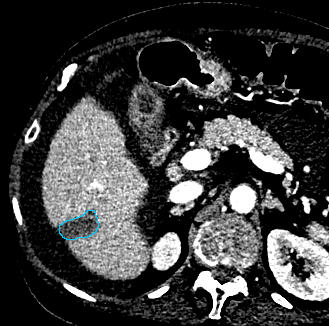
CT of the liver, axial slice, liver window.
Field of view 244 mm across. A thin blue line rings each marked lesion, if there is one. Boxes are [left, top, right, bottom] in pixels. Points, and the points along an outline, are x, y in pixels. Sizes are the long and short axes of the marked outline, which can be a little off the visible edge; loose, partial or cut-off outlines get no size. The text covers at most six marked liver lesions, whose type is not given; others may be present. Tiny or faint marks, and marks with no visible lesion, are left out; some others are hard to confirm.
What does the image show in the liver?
An ovoid hypoattenuating lesion is seen in the right liver lobe, toward the back; it measures about 2.9 x 1.6 cm on this slice.
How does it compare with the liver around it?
Its attenuation is about 65 HU; the adjacent liver is about 125 HU.